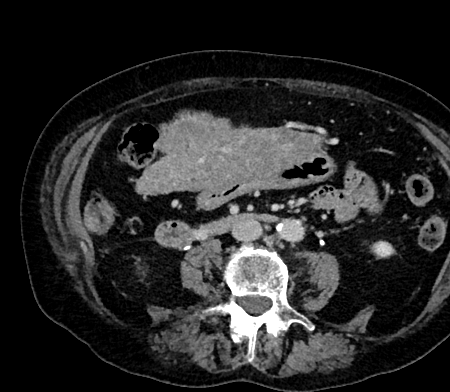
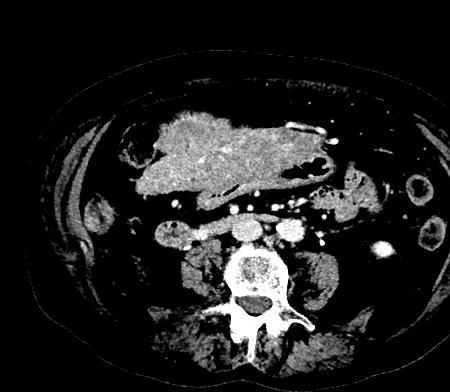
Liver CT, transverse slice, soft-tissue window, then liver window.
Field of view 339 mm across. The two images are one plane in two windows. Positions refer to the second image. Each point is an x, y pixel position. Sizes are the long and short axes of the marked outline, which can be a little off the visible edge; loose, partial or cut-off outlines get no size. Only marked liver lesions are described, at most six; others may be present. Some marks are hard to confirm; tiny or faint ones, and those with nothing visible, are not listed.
FINDINGS: There is a hyperattenuating lesion in the left lobe. Location on the image: (273, 134).
Summary: Hyperattenuating lesion in the left lobe.